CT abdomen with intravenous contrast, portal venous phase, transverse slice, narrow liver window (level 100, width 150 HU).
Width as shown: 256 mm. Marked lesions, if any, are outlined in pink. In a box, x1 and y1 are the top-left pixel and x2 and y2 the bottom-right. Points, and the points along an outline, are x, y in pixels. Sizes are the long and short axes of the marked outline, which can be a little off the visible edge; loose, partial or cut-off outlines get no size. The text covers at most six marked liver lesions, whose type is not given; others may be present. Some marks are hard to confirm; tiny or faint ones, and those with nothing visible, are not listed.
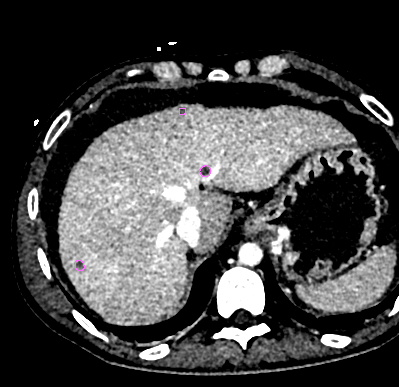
FINDINGS: This slice shows three marked liver lesions. (1) Hypoattenuating focal lesion, 6 mm, in the liver, at (205, 171). (2) Hypoattenuating focal lesion, 6 mm, in the right liver lobe, posteriorly, at (79, 265). (3) 4 mm hypoattenuating lesion in the liver, at (182, 111). All are too small to characterize.
IMPRESSION: Multiple liver lesions, up to 6 mm here. All are hypoattenuating to the liver.